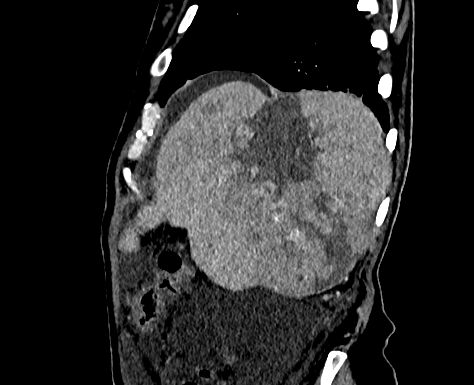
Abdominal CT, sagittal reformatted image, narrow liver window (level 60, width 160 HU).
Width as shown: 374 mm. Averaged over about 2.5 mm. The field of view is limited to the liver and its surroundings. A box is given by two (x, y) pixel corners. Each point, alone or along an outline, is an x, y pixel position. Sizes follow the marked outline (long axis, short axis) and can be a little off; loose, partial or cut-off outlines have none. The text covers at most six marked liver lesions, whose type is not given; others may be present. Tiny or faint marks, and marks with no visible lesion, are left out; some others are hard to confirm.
- Findings: This plane shows two marked liver lesions. (1) Large lesion in the right liver lobe, at (314, 146). (2) Ovoid faintly hypoattenuating lesion, 1.8 x 1.3 cm, in the right liver lobe, outline (218, 100) (220, 100) (223, 104) (222, 111) (217, 113) (213, 117) (207, 117) (202, 112) (204, 106) (208, 101) (213, 101) (214, 103).
- Impression: Multiple liver lesions in the right lobe.